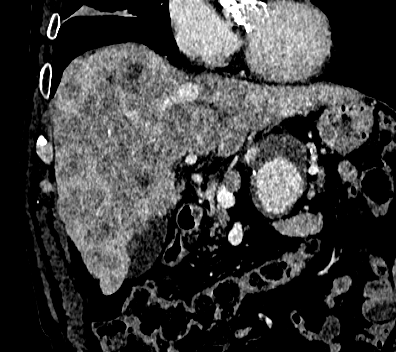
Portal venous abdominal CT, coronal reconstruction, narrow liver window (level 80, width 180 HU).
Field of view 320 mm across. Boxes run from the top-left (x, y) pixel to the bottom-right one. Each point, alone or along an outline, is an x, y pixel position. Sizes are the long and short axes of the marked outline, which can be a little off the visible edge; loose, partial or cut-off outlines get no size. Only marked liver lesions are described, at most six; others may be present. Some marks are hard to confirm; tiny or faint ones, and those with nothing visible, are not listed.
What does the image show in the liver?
This plane shows at least three marked areas that join into one lesion outside it. (1a) Large hypoattenuating part in the liver, at (99, 218). (1b) Hypoattenuating part, in the right lobe, at (76, 165). (1c) 15 x 14 mm round hypoattenuating part in the right hepatic lobe, within (63, 82) to (79, 99).
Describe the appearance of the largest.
Part 1a is hypoattenuating to the liver parenchyma by about 20 HU (70 versus 90 HU). It could be a cluster of lesions or two adjacent lesions that have merged.